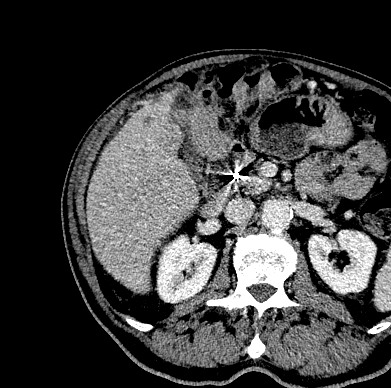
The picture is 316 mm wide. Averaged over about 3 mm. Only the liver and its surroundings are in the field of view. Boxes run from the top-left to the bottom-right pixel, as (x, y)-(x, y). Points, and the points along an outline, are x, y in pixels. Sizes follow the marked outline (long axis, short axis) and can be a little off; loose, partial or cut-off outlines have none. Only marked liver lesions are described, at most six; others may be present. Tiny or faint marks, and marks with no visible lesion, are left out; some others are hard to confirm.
Portal venous liver CT, axial image, liver window.
FINDINGS: Hypoattenuating lesion in the right hepatic lobe, about 0.4 cm. It is too small to characterize. Position: (146, 118)-(149, 122).
Summary: Hypoattenuating lesion in the right hepatic lobe, 4 mm on this slice.